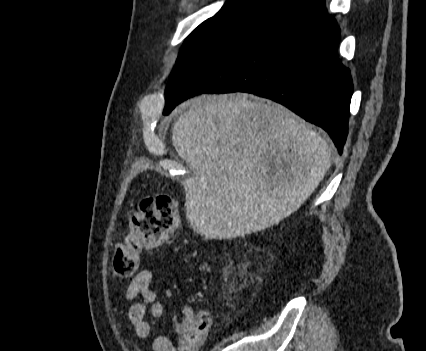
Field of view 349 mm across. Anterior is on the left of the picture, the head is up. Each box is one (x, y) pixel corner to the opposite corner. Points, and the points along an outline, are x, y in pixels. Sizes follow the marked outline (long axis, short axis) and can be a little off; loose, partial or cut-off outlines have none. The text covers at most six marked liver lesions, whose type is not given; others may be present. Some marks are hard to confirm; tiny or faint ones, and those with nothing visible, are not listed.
CT of the upper abdomen, portal venous phase, sagittal reformatted image, abdominal window (level 50, width 400 HU).
{"findings": "There is a large hypoattenuating lesion in the right liver lobe.", "appearance": "Its attenuation is about 65 HU; the adjacent liver is about 85 HU.", "position": "(258, 152).", "impression": "Large hypoattenuating lesion in the right liver lobe on this plane."}